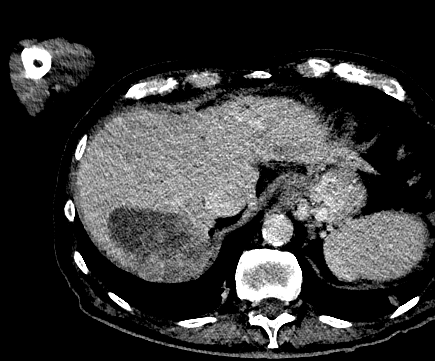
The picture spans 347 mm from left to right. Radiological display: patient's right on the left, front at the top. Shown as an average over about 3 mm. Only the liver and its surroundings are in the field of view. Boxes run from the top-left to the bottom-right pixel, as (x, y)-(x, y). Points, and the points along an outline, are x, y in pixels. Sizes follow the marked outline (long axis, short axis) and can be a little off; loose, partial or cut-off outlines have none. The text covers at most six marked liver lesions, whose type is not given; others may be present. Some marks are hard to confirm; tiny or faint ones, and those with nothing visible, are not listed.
Portal venous liver CT, axial image, liver window.
On this image: There is a large hypoattenuating, poorly enhancing mass lesion in the right hepatic lobe. Its attenuation is about 40 HU; the adjacent liver is about 75 HU. Location on the image: (148, 238).
IMPRESSION: Large hypoattenuating, poorly enhancing mass lesion in the right hepatic lobe on this slice.